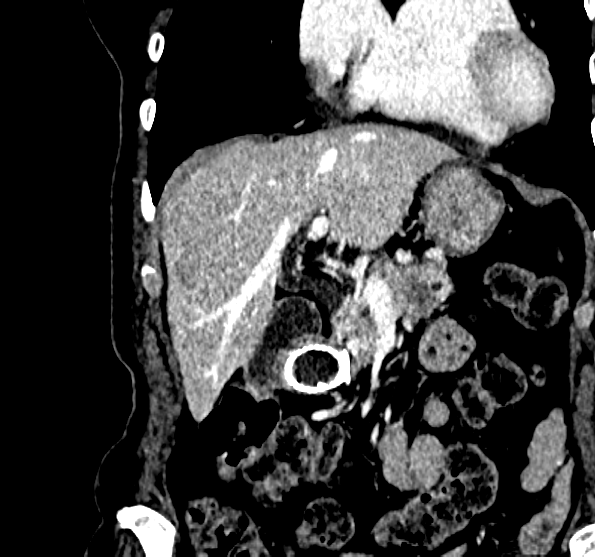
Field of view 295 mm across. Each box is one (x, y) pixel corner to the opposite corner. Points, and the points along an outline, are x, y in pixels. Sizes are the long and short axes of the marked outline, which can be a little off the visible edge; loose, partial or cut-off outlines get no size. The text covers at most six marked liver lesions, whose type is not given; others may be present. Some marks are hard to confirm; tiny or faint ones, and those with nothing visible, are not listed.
CT of the liver with intravenous contrast, portal venous phase, coronal reformatted image, liver window, W 200 L 100.
Findings: This plane shows a hypoattenuating lesion in the right lobe. It measures about 100 HU against about 125 HU in the liver around it. Location on the image: (185, 275).
Conclusion: Hypoattenuating lesion in the right lobe.